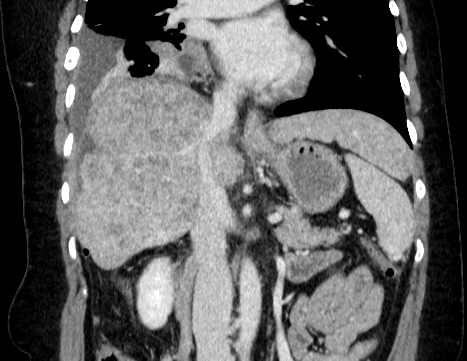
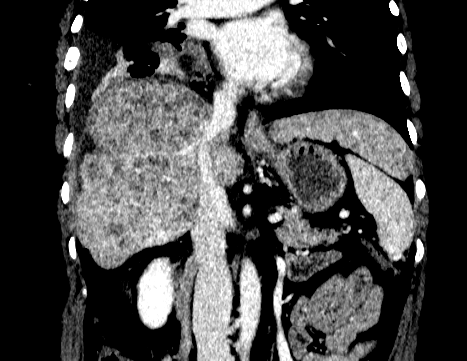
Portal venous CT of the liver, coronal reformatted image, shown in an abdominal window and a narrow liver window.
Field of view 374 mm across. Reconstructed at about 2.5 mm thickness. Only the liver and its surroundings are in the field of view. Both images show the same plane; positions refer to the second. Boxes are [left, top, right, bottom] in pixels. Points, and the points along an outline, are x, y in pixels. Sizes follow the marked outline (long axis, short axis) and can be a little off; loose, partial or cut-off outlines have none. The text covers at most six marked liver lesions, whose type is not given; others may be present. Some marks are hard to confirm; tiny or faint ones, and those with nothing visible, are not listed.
This plane shows at least three marked areas, which belong to at least two liver lesions. (1a) Large faintly hypoattenuating part, in the liver, at (171, 114). (1b) Large mildly hypoattenuating part, mostly in the right hepatic lobe, at (155, 167). (2) Hypoattenuating lesion in the liver, at (217, 146). Part 1a is hypoattenuating to the liver parenchyma by about 15 HU (90 versus 105 HU).